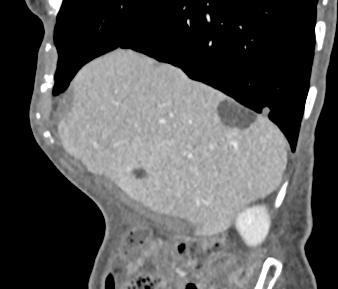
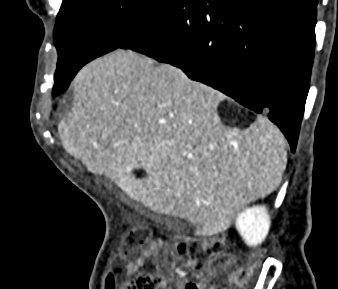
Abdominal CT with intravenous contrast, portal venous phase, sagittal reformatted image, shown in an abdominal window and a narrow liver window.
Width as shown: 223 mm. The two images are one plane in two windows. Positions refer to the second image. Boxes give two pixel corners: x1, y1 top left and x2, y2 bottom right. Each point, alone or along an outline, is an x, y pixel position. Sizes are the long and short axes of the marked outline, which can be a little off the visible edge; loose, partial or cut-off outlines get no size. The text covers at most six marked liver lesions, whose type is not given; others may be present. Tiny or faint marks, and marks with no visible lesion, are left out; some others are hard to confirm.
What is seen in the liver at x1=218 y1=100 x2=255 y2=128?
Hypoattenuating focal lesion in the right hepatic lobe, toward the back, subcapsular, about 26 by 17 mm. It measures about 30 HU against about 120 HU in the liver around it. It is well circumscribed.
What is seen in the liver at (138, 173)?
Hypoattenuating lesion in the right hepatic lobe. This plane passes near its edge.